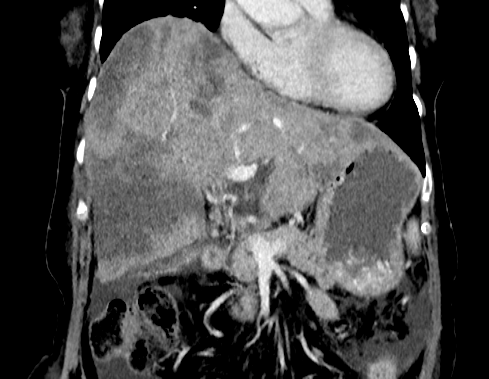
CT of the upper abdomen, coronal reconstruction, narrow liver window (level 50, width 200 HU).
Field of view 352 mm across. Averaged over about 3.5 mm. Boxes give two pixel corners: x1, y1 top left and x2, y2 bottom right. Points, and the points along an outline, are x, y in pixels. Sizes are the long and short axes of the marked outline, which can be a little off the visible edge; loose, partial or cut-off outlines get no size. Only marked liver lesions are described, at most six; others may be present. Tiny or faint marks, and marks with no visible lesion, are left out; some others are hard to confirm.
Findings: There are at least five marked areas on this plane; they are parts of at least two liver lesions. (1a) Large hypoattenuating part mainly in the right lobe, at (129, 197). (1b) Large hypoattenuating part, in the liver, subcapsular, at (200, 56). (2a) 2.5 x 1.5 cm oval hypoattenuating part in the left lobe, outline 331,160 342,161 341,170 332,178 325,181 324,179 319,179 311,174 311,165 315,164 316,162. (2b) 2.0 x 1.6 cm hypoattenuating part in the left hepatic lobe, outline 354,122 362,122 370,126 374,132 373,138 361,143 352,141 348,136 348,130. (2c) Slightly hypoattenuating part in the left liver lobe, at (326, 129). Part 1a's attenuation is about 30 HU; the adjacent liver is about 60 HU. Its outline is notched, as when neighboring lesions touch.
Summary: Multiple liver lesions in both lobes. All are hypoattenuating to the liver.